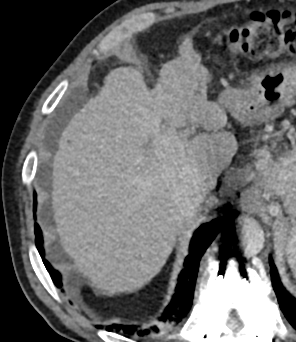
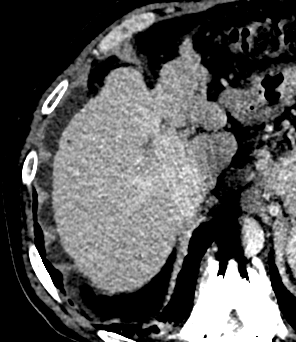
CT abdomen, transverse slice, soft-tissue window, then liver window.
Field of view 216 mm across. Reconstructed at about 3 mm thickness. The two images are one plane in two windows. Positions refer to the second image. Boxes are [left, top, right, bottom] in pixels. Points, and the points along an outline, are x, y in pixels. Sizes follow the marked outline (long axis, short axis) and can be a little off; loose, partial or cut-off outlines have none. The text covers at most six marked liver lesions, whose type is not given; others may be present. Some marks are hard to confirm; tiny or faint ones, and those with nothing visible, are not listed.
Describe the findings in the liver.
A hypoattenuating focal lesion is seen in the liver.
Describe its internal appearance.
It measures about 75 HU against about 100 HU in the liver around it.
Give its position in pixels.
Location on the image: (149, 149).